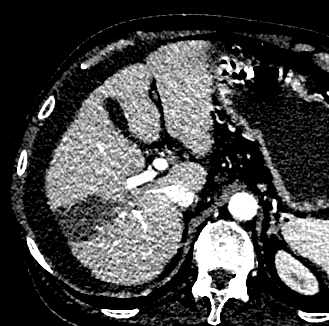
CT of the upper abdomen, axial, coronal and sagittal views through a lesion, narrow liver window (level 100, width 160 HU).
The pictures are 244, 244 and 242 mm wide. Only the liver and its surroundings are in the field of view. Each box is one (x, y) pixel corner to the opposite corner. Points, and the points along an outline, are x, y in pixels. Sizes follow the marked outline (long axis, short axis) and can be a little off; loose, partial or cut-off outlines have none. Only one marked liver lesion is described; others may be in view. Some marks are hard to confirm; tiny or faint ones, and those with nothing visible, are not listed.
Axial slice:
This slice shows an oval hypoattenuating mass in the right liver lobe, about 4.6 x 3.1 cm. It measures about 60 HU against about 120 HU in the liver around it. It is well defined. It lies within (55, 194) to (115, 240).
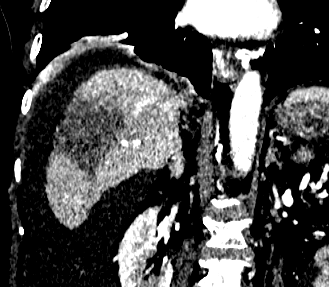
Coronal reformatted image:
6.2 x 5.3 cm. Position: (54, 97) to (124, 178).
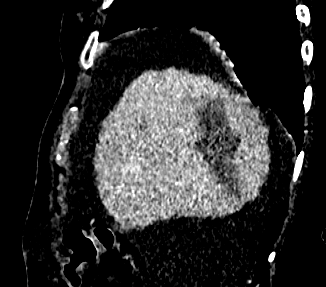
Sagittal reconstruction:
7.7 x 3.2 cm overall. Location on the image: (195, 97) to (240, 197).
IMPRESSION: The lesion is 5.4 x 3.8 x 7.5 cm in extent (transverse x anteroposterior x craniocaudal), about 47 mL.